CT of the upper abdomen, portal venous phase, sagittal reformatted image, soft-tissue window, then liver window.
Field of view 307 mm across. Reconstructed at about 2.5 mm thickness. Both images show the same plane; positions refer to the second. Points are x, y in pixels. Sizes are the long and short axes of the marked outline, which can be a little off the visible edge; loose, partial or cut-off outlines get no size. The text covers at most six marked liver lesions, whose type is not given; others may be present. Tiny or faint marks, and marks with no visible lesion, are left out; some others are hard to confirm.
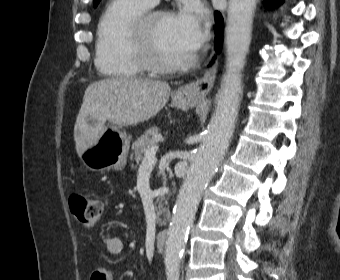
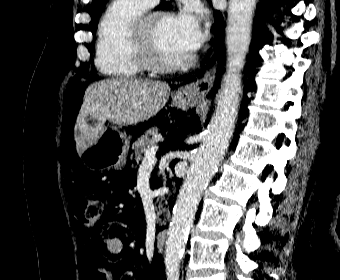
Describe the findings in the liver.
A hypoattenuating focal lesion is seen in the left lobe; it measures about 12 x 10 mm on this plane.
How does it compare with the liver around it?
Its attenuation is about 30 HU; the adjacent liver is about 80 HU.
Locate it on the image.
It lies at (90, 120).